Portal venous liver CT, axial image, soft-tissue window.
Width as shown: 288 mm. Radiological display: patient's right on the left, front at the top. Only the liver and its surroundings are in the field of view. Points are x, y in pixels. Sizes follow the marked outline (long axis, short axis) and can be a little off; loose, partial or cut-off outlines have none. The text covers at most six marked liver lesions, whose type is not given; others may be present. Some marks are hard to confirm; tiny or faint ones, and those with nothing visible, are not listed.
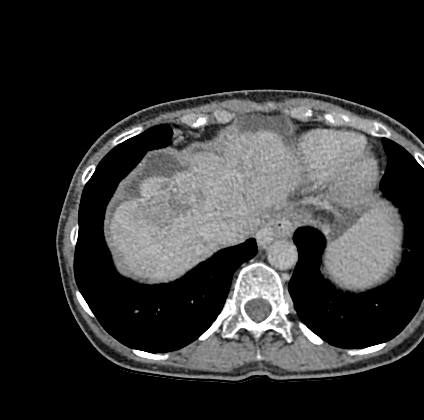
Findings: There is a hypoattenuating lesion mainly in the right lobe. Its attenuation is about 80 HU; the adjacent liver is about 105 HU. It shows heterogeneous contrast enhancement, from about 50 to 110 HU. Location on the image: (171, 198).
Impression: Hypoattenuating lesion mainly in the right lobe on this slice.